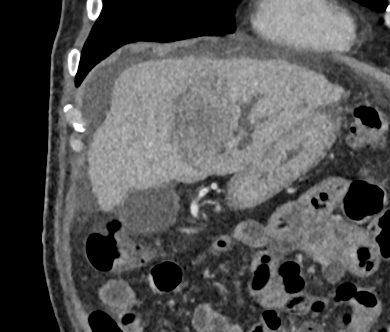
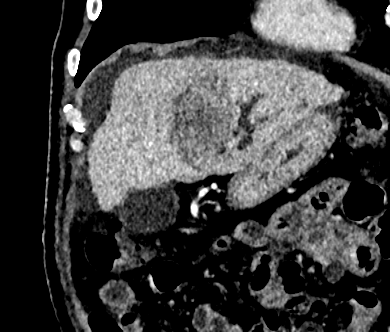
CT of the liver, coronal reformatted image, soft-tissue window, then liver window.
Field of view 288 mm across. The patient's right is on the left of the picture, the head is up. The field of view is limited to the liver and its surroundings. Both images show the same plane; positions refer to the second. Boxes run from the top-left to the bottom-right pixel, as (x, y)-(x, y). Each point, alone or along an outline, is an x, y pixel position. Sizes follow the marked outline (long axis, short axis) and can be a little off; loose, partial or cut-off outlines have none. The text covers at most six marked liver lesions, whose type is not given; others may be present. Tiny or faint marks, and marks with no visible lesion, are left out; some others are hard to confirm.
There is an ovoid hypoattenuating mass lesion in the left hepatic lobe, measuring about 7.9 x 5.2 cm. It is hypoattenuating to the liver parenchyma by about 25 HU (60 versus 85 HU). Outline: (201, 65) (210, 66) (215, 70) (220, 76) (226, 91) (239, 106) (238, 142) (236, 143) (236, 150) (232, 153) (229, 163) (223, 164) (212, 171) (200, 170) (183, 162) (169, 140) (174, 99) (182, 90) (183, 85) (190, 78) (197, 66).